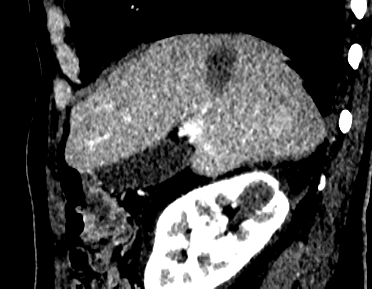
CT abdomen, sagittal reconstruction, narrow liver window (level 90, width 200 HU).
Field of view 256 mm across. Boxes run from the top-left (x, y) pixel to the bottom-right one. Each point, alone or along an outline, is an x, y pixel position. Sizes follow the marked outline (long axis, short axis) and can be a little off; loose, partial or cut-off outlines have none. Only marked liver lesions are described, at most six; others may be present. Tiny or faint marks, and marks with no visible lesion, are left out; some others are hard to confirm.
FINDINGS: This plane shows an ovoid hypoattenuating mass in the right hepatic lobe, about 37 x 21 mm. Its attenuation is about 45 HU; the adjacent liver is about 95 HU. Position: (205, 44) to (236, 95).
IMPRESSION: Ovoid hypoattenuating mass in the right hepatic lobe, up to 3.7 cm here.